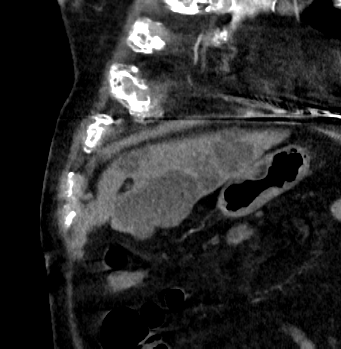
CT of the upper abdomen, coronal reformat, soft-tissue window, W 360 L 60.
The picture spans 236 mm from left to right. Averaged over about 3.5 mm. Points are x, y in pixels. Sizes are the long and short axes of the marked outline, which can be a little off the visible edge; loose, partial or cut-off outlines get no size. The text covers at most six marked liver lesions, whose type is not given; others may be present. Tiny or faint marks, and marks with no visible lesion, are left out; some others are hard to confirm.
{"findings": "Two marked liver lesions are seen on this plane. (1) Hypoattenuating lesion, 10.6 x 3.6 cm overall, in the liver, at (163, 202). (2) Hypoattenuating focal lesion, 2.2 x 1.3 cm, mostly in the right hepatic lobe, abutting the liver capsule, at (129, 164).", "appearance": "Lesion 1's attenuation is about 10 HU; the adjacent liver is about 40 HU. Its outline is notched, as when neighboring lesions touch.", "impression": "Multiple liver lesions, up to 10.6 cm here."}